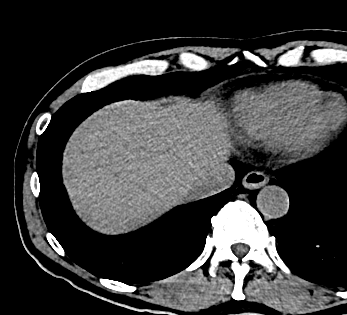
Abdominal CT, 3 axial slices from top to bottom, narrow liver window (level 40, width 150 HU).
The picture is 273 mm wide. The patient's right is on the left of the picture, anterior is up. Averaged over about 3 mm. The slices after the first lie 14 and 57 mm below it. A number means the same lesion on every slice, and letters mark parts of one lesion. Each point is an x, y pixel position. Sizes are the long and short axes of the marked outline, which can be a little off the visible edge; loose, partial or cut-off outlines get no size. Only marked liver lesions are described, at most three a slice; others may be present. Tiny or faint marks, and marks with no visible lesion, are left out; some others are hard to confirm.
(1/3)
No marked lesion here.
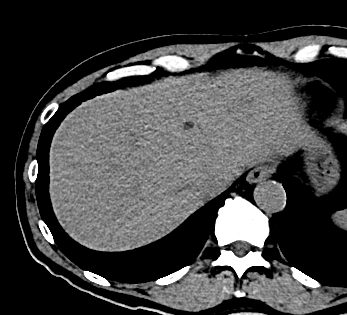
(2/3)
(1) This slice shows a focal lesion in the liver, about 8 by 6 mm. It is too small to characterize. Location on the image: (188, 125).
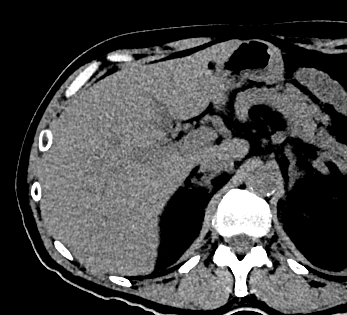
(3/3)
No marked lesion here.
Conclusion: One marked liver lesion is seen on these slices.